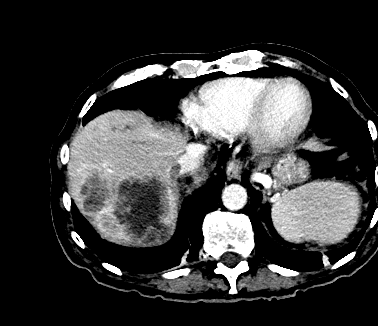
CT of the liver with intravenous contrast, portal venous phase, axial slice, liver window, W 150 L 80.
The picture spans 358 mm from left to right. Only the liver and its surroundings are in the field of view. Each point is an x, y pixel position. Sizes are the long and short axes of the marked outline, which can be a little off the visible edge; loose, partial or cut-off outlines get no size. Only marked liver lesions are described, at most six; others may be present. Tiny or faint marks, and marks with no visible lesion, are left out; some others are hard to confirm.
On this image: There are three marked areas on this slice; they are parts of two liver lesions. (1a) 67 by 59 mm rounded hypoattenuating, poorly enhancing part in the right hepatic lobe, at (140, 206). (1b) Ovoid hypoattenuating part, 38 by 29 mm, in the right lobe, at (93, 195). (2) Hypoattenuating lesion, 9 by 7 mm, in the liver, at (176, 168). At this size, lesion 2 is too small to characterize. Part 1a measures about 40 HU against about 100 HU in the liver around it.
Summary: Multiple liver lesions, up to 6.7 cm here. All are hypoattenuating to the liver.